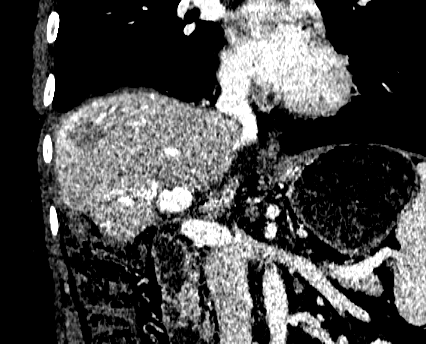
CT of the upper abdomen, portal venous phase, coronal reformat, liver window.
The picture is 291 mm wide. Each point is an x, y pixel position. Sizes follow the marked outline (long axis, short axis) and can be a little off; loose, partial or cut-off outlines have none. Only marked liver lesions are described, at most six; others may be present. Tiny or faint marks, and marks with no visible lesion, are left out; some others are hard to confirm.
On this image: A hypoattenuating lesion is seen in the right lobe. It is hypoattenuating to the liver parenchyma by about 30 HU (95 versus 125 HU). Position: (84, 136).
Impression: Hypoattenuating lesion in the right lobe.